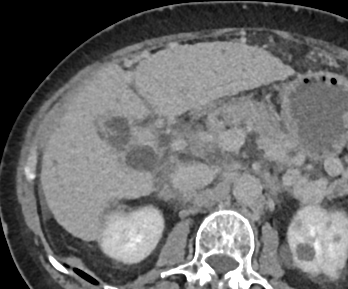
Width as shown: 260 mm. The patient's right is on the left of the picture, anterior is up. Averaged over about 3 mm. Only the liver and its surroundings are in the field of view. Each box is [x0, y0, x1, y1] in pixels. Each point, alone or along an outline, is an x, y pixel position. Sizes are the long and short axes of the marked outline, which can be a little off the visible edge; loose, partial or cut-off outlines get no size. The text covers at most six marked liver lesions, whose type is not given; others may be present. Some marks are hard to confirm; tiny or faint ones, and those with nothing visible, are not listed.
CT abdomen with intravenous contrast, portal venous phase, axial slice, soft-tissue window.
FINDINGS: There is a hypoattenuating lesion in the right hepatic lobe, measuring about 0.5 cm. At this size it is too small to characterize. Its bounding box is [52, 160, 57, 165].
Summary: Hypoattenuating lesion, 5 mm, in the right hepatic lobe.